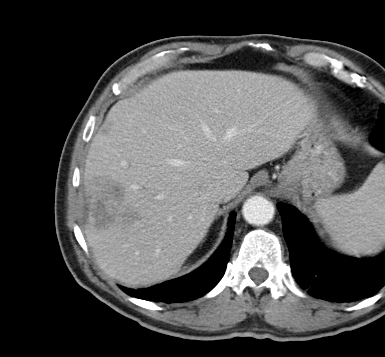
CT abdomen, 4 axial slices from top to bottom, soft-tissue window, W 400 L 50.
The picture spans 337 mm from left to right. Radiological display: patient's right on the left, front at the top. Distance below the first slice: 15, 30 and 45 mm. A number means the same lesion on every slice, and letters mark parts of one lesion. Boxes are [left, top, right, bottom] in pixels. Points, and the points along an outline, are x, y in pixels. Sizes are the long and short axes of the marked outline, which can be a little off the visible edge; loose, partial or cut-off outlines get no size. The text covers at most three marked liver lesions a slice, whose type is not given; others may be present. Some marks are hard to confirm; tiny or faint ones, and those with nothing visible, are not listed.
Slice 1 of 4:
Two focal liver lesions are marked on this slice. (1) 53 x 42 mm hypoattenuating lesion in the right liver lobe, within [86, 177, 138, 229]. (2) Hypoattenuating focal lesion in the right hepatic lobe, anteriorly, at (105, 130). Lesion 1's attenuation is about 70 HU; the adjacent liver is about 105 HU.
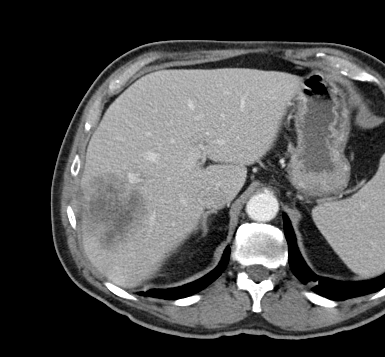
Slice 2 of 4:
(1) There is a hypoattenuating lesion in the right liver lobe, measuring about 68 x 58 mm. It measures about 55 HU against about 110 HU in the liver around it. Location on the image: [80, 173, 146, 250].
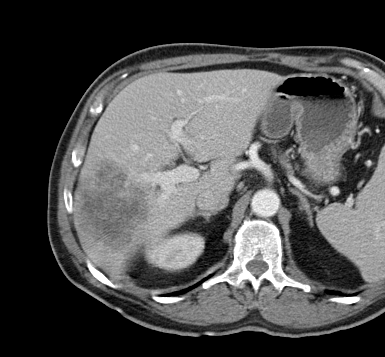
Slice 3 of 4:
(1) A hypoattenuating mass lesion is seen in the right liver lobe; it measures about 81 x 64 mm on this slice. It measures about 50 HU against about 105 HU in the liver around it. Position: [77, 159, 148, 250].
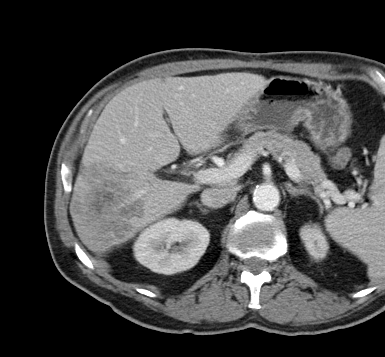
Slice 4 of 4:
(1) This slice shows a hypoattenuating mass lesion in the right lobe, about 72 x 55 mm. It is hypoattenuating to the liver parenchyma by about 35 HU (70 versus 105 HU). Location on the image: [73, 164, 143, 241].
Summary: Two marked liver lesions are seen on these slices in the right lobe. The largest is 6.7 x 8.4 x 9.5 cm in extent (transverse x anteroposterior x craniocaudal), about 180 mL.